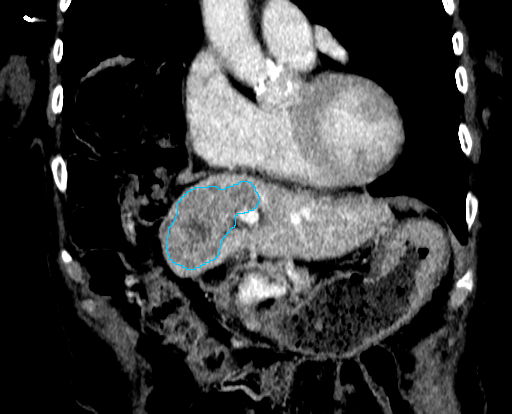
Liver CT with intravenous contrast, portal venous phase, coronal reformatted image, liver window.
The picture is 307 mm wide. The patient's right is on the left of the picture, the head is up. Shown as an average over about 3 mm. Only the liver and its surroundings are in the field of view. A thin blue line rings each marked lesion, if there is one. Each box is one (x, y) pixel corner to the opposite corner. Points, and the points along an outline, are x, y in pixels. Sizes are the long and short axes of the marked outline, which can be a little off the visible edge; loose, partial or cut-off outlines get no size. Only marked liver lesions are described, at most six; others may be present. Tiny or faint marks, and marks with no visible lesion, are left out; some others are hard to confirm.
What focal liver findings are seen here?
A lesion with heterogeneous contrast enhancement is seen in the liver; it measures about 66 x 36 mm on this plane.